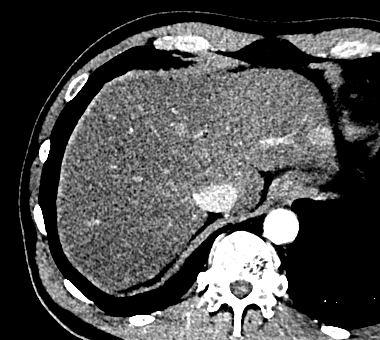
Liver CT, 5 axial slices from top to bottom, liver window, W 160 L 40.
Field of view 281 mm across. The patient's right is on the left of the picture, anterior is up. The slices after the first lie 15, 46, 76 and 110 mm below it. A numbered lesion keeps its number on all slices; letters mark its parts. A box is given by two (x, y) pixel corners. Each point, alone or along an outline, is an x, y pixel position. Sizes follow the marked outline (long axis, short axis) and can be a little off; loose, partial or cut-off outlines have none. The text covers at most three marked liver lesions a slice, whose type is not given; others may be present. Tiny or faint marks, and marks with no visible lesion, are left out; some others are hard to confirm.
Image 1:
(1) A lesion is seen in the left hepatic lobe, subcapsular; it measures about 18 x 14 mm on this slice. Its bounding box is (309, 129)-(331, 147).
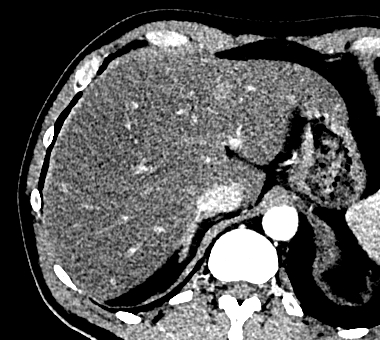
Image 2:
(2) There is a rounded lesion in the left liver lobe, measuring about 13 x 12 mm. Location on the image: (213, 84)-(229, 98).
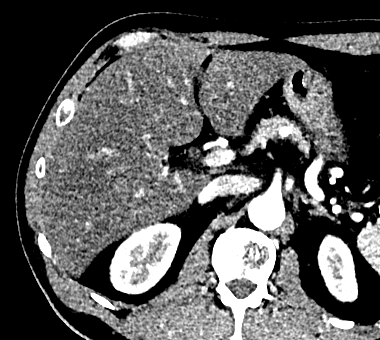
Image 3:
No focal liver lesion is marked on this slice.
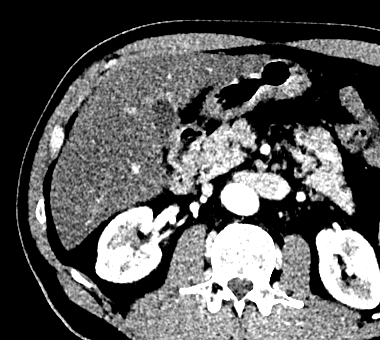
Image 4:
No liver lesion is outlined on this slice.
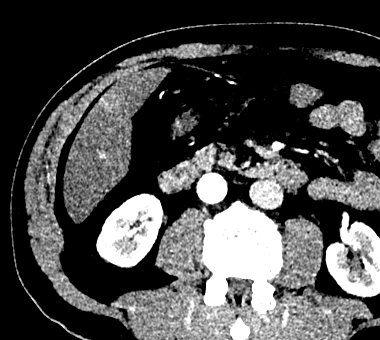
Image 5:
(3) There is a focal lesion in the right liver lobe, measuring about 14 x 11 mm. It lies within (102, 96)-(119, 109).
Conclusion: Three marked liver lesions are seen on these slices in both lobes.